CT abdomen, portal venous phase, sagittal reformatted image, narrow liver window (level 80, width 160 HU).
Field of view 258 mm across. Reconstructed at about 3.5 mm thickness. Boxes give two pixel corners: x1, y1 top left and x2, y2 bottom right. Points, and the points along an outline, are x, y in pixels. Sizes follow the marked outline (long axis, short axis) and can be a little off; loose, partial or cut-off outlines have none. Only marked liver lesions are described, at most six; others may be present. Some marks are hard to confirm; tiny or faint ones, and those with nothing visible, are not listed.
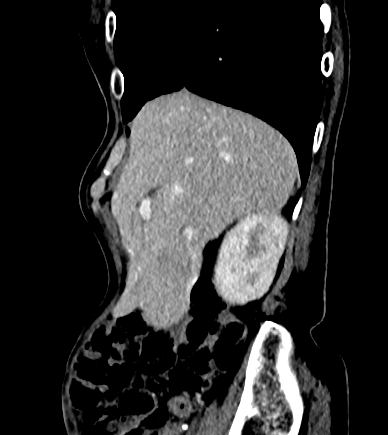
Findings: This plane shows a slightly hypoattenuating focal lesion in the right liver lobe. This plane passes near its edge. Its attenuation is about 85 HU; the adjacent liver is about 95 HU. It may consist of adjoining lesions. It lies at (185, 267).
Impression: Slightly hypoattenuating focal lesion in the right liver lobe.